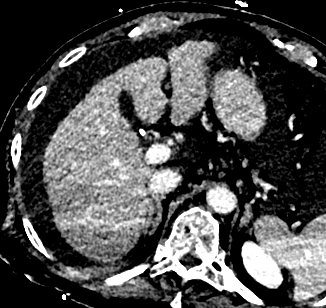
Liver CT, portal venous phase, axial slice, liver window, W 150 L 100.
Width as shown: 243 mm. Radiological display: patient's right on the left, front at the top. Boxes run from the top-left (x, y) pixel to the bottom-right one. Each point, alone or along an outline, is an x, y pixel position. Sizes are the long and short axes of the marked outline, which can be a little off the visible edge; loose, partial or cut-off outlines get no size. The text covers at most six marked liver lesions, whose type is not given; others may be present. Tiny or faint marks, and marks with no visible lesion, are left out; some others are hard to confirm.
This slice shows a faintly hypoattenuating lesion in the right hepatic lobe. It is hypoattenuating to the liver parenchyma by about 15 HU (100 versus 115 HU). It lies at (78, 196).